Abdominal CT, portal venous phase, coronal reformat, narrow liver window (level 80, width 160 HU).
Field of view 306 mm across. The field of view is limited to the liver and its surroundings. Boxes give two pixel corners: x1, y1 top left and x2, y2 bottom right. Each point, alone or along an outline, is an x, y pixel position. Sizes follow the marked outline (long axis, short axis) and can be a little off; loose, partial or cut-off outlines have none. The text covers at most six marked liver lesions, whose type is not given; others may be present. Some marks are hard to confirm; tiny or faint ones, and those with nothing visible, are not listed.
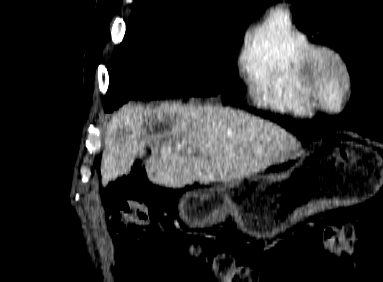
Two marked liver lesions are seen on this plane. (1) Hypoattenuating lesion in the liver, at (160, 129). (2) 1.5 x 1.3 cm hypoattenuating focal lesion in the right liver lobe, within x1=113 y1=128 x2=131 y2=143. Lesion 1's attenuation is about 70 HU; the adjacent liver is about 95 HU.